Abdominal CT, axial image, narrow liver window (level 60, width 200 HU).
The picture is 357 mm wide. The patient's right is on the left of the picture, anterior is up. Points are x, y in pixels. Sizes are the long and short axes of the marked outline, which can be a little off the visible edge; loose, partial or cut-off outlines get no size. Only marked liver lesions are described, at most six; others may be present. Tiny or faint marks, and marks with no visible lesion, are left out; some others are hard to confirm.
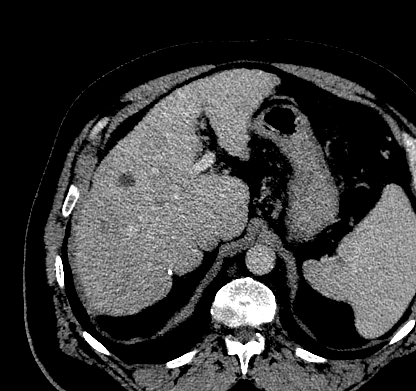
This slice shows a hypoattenuating lesion in the right liver lobe, about 15 x 12 mm. It is hypoattenuating to the liver parenchyma by about 55 HU (20 versus 75 HU).